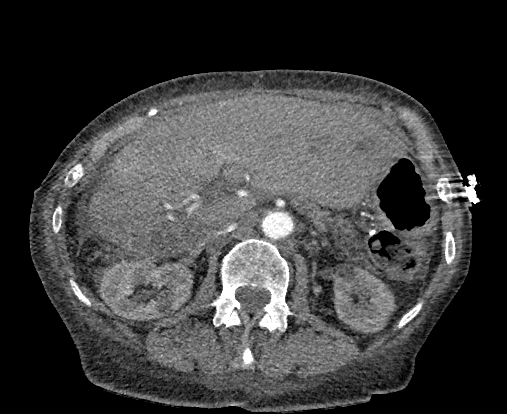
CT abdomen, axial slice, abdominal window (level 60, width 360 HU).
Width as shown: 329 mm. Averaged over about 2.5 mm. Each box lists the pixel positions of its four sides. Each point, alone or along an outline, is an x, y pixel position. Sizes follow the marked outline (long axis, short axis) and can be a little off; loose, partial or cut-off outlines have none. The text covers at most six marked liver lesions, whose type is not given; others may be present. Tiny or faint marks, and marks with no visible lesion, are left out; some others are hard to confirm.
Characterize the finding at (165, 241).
Lesion in the right hepatic lobe. It is larger on the slices above.
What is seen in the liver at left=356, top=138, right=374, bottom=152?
Focal lesion in the left lobe, about 13 by 8 mm.